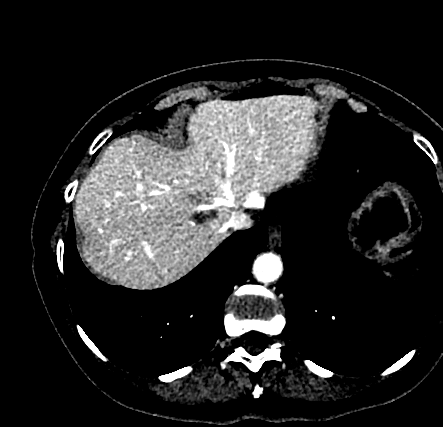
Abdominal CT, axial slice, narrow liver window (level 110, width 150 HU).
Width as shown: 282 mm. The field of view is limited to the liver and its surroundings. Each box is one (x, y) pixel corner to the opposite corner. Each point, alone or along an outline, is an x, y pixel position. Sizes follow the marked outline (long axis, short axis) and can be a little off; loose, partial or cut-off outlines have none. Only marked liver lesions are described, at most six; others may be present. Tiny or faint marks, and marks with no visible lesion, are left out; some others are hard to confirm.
- Findings: This slice shows an ovoid hypoattenuating lesion in the liver. It is larger on the slices below.
- Appearance: It measures about 55 HU against about 130 HU in the liver around it. It is well circumscribed.
- Position: (200, 217).
- Impression: Ovoid hypoattenuating lesion in the liver on this slice.